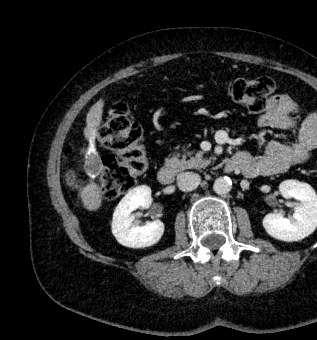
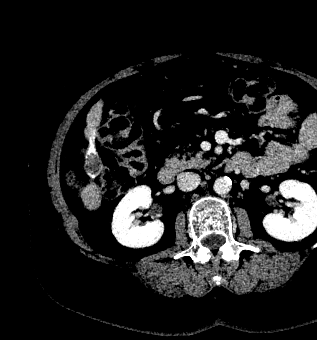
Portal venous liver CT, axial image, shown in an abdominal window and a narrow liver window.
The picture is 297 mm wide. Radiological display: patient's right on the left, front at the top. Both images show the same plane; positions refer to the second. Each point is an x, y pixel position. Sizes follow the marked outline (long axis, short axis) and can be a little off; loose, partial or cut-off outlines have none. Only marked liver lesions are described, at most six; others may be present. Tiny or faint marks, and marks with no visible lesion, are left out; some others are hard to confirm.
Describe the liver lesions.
There is a lesion in the right hepatic lobe, measuring about 2.1 x 1.6 cm.